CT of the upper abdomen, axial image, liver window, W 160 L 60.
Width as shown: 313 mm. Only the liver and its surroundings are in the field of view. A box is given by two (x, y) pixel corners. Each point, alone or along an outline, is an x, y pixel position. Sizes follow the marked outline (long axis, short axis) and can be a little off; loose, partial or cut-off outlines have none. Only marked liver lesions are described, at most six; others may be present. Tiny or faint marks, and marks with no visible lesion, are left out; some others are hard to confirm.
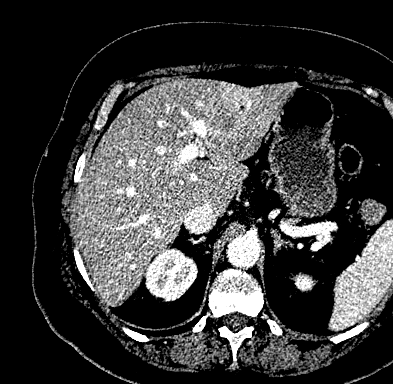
On this image: A hypoattenuating focal lesion is seen in the left liver lobe. This slice passes near its upper end. It lies at (227, 124).
Summary: Hypoattenuating focal lesion in the left liver lobe.